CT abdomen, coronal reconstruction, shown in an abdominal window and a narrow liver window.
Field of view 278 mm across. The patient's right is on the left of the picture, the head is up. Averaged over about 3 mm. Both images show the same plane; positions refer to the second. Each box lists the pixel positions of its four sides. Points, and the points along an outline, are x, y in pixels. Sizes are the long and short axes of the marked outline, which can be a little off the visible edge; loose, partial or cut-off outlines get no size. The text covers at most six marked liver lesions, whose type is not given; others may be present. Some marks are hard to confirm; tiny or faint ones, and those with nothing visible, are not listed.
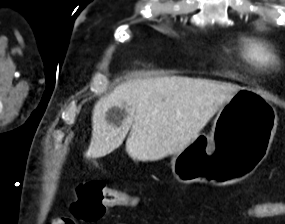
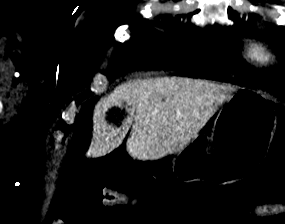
{"findings": "Hypoattenuating focal lesion in the right liver lobe, about 22 by 21 mm.", "appearance": "Its attenuation is about 5 HU; the adjacent liver is about 110 HU. It is well circumscribed.", "position": "Its edge follows (112, 106) (118, 106) (119, 108) (123, 108) (127, 113) (125, 118) (118, 126) (108, 122) (106, 119) (106, 113).", "impression": "Hypoattenuating focal lesion, 2.2 cm, in the right liver lobe."}